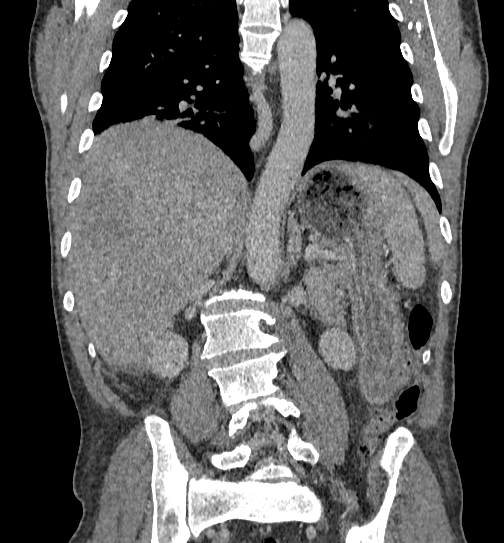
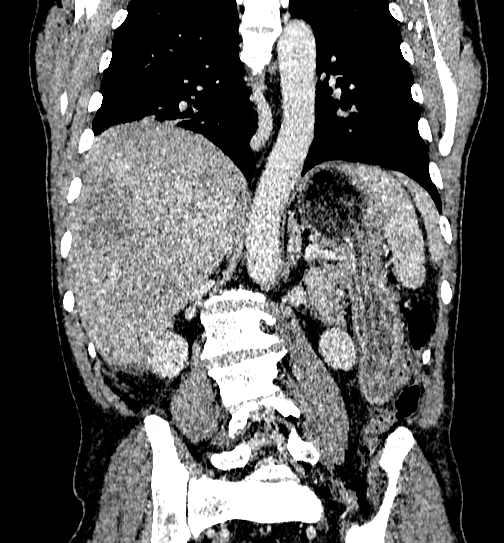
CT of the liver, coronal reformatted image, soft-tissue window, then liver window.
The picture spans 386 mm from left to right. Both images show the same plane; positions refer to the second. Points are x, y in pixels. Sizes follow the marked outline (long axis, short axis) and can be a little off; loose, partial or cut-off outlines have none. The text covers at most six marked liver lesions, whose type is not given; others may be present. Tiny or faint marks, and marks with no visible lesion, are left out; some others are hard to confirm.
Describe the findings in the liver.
There is a mildly hypoattenuating lesion in the right lobe.
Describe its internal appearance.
It measures about 50 HU against about 65 HU in the liver around it.
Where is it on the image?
Position: (110, 223).